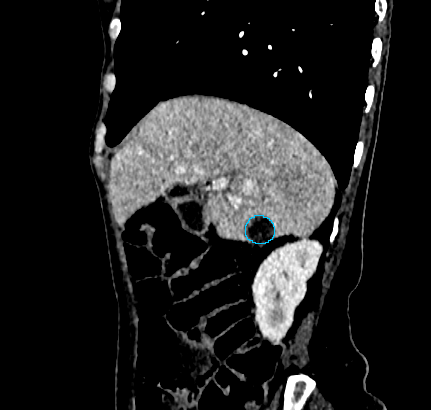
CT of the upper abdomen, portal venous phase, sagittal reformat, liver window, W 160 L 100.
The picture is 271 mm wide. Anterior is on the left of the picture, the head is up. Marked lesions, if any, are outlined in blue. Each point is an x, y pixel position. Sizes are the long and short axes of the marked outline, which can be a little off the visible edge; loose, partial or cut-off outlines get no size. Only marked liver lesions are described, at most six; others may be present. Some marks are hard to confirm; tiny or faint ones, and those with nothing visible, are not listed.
Description: This plane shows a round hypoattenuating lesion in the right liver lobe, abutting the liver capsule, about 18 by 17 mm. It measures about 25 HU against about 115 HU in the liver around it. It is well circumscribed.
Conclusion: Round hypoattenuating lesion in the right liver lobe, 1.8 cm on this plane.